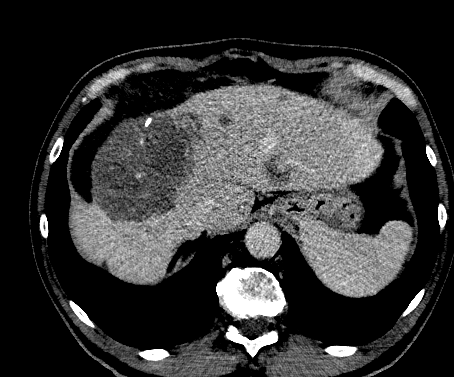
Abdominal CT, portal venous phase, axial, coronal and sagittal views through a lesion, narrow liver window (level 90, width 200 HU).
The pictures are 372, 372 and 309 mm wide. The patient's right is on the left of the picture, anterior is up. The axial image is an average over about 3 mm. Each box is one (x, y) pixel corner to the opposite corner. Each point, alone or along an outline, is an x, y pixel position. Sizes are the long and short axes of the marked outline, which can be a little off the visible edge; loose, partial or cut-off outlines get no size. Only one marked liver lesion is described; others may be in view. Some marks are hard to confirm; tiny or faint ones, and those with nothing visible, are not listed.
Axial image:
Hypoattenuating focal lesion in the left hepatic lobe, about 26 x 20 mm. It is hypoattenuating to the liver parenchyma by about 45 HU (60 versus 105 HU). It enhances only in part, measuring from about 30 to 105 HU. It lies within (264, 157) to (290, 185).
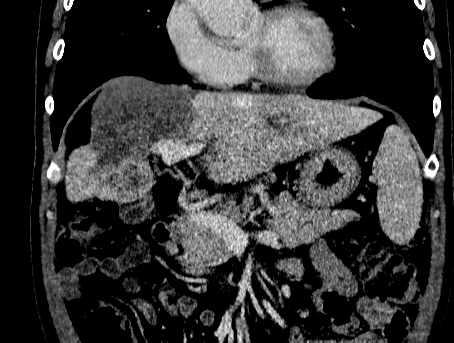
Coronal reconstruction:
Position: (278, 122).
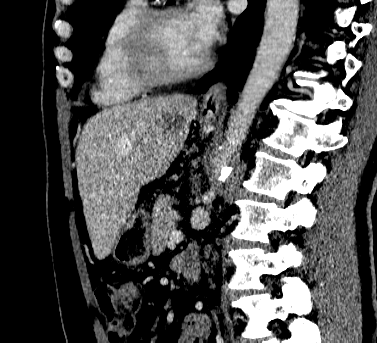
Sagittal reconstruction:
24 x 20 mm. Position: (157, 111) to (185, 134).
Impression: Hypoattenuating focal lesion in the left hepatic lobe.